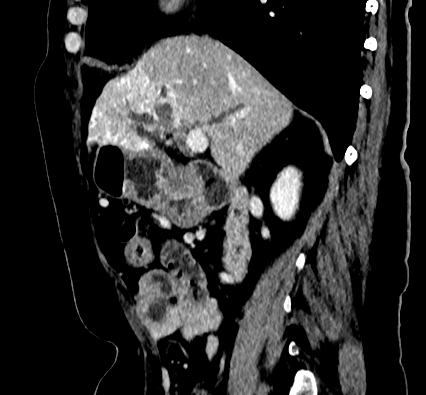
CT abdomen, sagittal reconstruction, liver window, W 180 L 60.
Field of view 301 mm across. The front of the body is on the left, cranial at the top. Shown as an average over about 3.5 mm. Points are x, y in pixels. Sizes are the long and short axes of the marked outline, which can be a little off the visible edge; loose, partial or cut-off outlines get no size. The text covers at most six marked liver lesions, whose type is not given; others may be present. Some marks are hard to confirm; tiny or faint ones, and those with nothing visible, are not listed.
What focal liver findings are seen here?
A hypoattenuating lesion is seen in the liver; it measures about 1.4 x 1.1 cm on this plane.
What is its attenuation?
It measures about 35 HU against about 80 HU in the liver around it.
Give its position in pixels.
It lies at (164, 110).